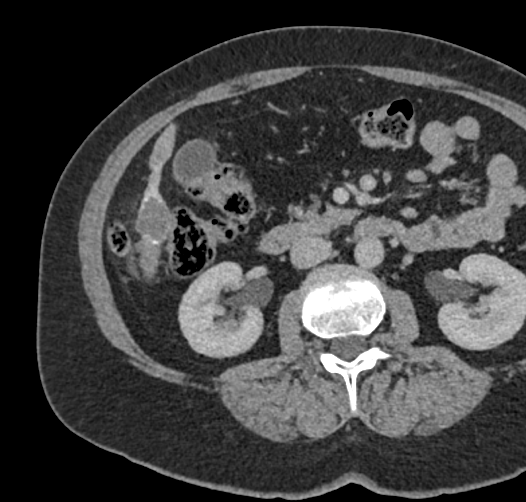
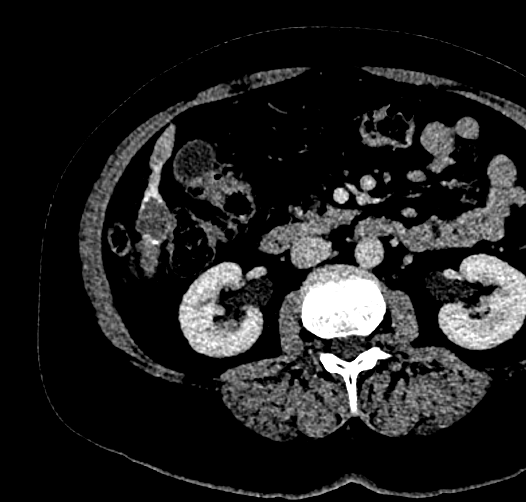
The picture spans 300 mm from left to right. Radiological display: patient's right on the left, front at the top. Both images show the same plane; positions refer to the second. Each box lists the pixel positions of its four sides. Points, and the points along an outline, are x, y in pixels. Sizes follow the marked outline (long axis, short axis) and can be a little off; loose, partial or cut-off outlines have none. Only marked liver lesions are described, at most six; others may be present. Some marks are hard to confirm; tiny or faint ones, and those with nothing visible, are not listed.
CT abdomen with intravenous contrast, portal venous phase, axial image, shown in an abdominal window and a narrow liver window.
An ovoid lesion is seen in the right liver lobe; it measures about 2.4 x 1.8 cm on this slice. Its outline runs through (147, 198) (157, 198) (168, 217) (168, 229) (164, 235) (158, 238) (143, 234) (138, 228) (140, 208).